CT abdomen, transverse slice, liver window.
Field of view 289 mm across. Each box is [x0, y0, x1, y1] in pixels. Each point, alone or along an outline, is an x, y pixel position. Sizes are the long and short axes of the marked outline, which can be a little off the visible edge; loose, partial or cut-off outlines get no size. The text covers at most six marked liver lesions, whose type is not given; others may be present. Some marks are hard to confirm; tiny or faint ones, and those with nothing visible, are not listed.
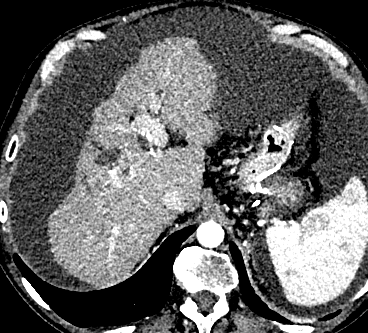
- Findings: A heterogeneous mass is seen mostly in the right hepatic lobe.
- Appearance: It is heterogeneous, ranging from about 5 to 75 HU.
- Position: It lies at (100, 159).
- Impression: Heterogeneous mass mostly in the right hepatic lobe.